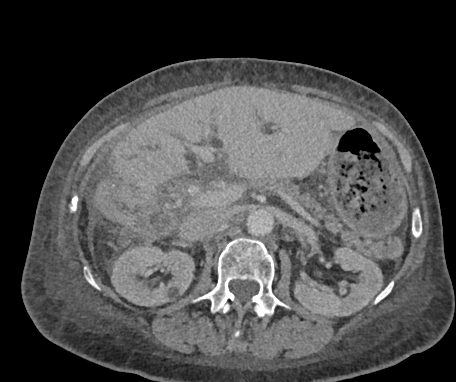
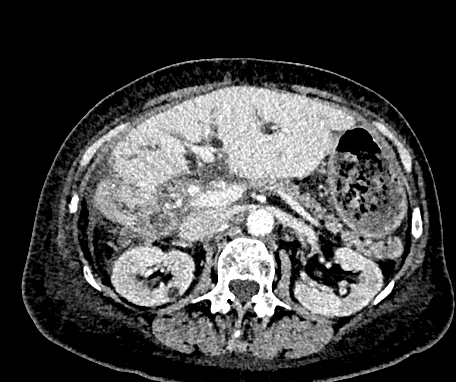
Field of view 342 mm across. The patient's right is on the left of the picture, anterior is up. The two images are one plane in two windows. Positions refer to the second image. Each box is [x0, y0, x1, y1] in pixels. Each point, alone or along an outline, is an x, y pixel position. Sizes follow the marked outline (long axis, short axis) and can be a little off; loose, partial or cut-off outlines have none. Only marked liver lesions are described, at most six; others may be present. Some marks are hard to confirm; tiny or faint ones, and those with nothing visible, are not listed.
Liver CT, axial slice, shown in an abdominal window and a narrow liver window.
On this image: This slice shows two marked liver lesions. (1) Lobulated hypoattenuating lesion, in the right lobe, at (159, 220). This slice passes near its lower end. (2) Hypoattenuating focal lesion in the right hepatic lobe, at (122, 207). Lesion 1 measures about 35 HU against about 55 HU in the liver around it. Its outline is notched, as when neighboring lesions touch.
IMPRESSION: Multiple liver lesions in the right lobe.